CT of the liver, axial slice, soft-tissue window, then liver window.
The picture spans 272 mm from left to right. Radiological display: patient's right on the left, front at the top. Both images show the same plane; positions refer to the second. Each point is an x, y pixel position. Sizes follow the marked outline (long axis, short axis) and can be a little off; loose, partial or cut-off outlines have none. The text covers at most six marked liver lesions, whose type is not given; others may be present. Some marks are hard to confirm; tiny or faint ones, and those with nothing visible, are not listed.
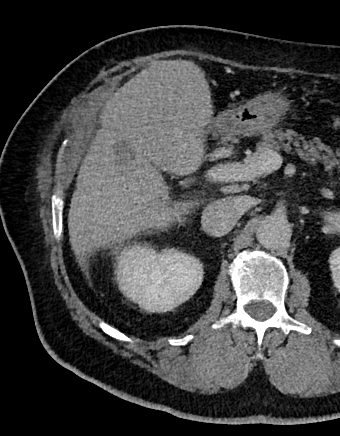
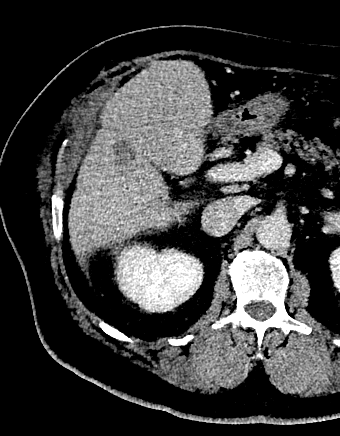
{"findings": "A rounded hypoattenuating lesion is seen in the right liver lobe. This slice passes near its lower end.", "appearance": "Its attenuation is about 30 HU; the adjacent liver is about 55 HU.", "position": "(124, 154).", "impression": "Rounded hypoattenuating lesion in the right liver lobe."}